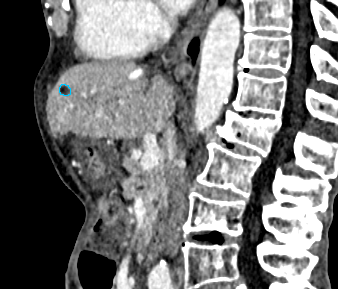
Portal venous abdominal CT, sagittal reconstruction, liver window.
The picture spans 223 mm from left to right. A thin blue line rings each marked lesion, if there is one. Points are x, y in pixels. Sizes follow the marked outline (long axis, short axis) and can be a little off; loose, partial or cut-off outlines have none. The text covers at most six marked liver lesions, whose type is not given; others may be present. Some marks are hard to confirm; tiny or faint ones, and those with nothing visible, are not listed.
A hypoattenuating lesion is seen in the left hepatic lobe; it measures about 0.7 cm on this plane. It is too small to characterize.